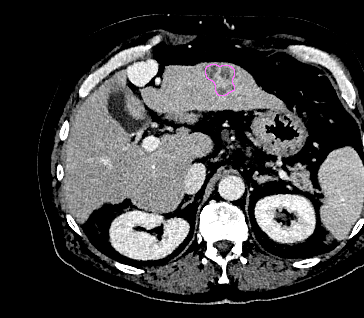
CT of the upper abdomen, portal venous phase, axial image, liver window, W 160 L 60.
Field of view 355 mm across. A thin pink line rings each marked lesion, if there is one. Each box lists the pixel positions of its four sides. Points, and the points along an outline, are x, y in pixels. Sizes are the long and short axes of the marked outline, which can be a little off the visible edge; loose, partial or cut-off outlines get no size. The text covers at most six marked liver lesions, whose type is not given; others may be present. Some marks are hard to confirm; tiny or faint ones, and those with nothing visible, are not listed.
Findings: Hypoattenuating lesion in the left lobe, about 3.3 x 2.6 cm. It measures about 65 HU against about 85 HU in the liver around it.
Conclusion: Hypoattenuating lesion in the left lobe, up to 3.3 cm here.